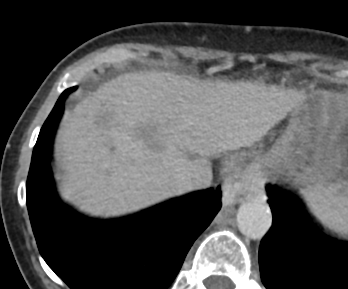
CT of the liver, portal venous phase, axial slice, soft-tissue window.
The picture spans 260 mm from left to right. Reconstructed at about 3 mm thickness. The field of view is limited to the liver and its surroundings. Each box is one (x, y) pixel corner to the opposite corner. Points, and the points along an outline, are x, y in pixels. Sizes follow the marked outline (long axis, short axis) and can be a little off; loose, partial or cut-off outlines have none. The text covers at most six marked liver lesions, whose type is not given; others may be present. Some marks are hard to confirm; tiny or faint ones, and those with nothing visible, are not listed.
- Findings: Two focal liver lesions are marked on this slice. (1) Oval hypoattenuating focal lesion in the liver, at (149, 132). It is larger on the slices above. (2) Hypoattenuating focal lesion, 18 x 15 mm, in the right liver lobe, outline 103,106 107,106 110,108 114,116 112,125 107,129 100,128 95,123 95,116.
- Appearance: Lesion 1 is hypoattenuating to the liver parenchyma by about 30 HU (65 versus 95 HU).
- Impression: Two liver lesions on this slice.